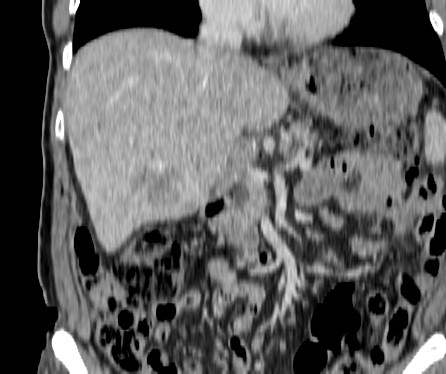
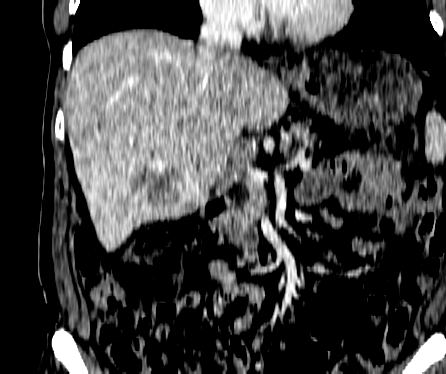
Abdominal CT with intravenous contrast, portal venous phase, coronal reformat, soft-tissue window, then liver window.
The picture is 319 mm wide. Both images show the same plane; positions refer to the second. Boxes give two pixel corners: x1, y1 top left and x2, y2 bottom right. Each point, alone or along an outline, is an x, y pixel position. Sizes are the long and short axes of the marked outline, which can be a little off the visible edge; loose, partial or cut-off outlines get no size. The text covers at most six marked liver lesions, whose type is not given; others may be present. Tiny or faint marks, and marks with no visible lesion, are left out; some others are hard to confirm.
{"findings": "Hypoattenuating mass mainly in the right lobe, about 36 by 27 mm.", "appearance": "Its attenuation is about 80 HU; the adjacent liver is about 110 HU.", "position": "Its edge follows 145,168 148,171 154,171 155,175 162,175 163,171 178,171 180,181 177,185 177,198 174,199 172,205 150,205 143,198 142,191 135,191 132,188 132,178 135,175 140,175 141,171 144,171.", "impression": "Hypoattenuating mass, 3.6 cm, mainly in the right lobe."}